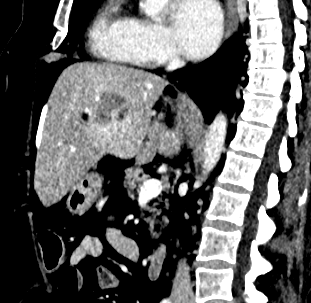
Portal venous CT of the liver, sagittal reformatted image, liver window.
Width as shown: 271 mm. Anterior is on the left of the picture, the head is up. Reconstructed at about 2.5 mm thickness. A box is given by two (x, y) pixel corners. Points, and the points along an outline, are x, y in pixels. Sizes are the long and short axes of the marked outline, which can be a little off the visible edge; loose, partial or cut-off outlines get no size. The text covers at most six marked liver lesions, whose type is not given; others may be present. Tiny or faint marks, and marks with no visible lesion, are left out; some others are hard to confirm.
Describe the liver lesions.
Round hypoattenuating lesion in the left liver lobe, about 32 x 30 mm.
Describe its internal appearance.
Its attenuation is about 70 HU; the adjacent liver is about 100 HU. It enhances unevenly, from about 50 to 105 HU.
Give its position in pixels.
Its outline runs through (104, 92) (113, 92) (119, 94) (124, 98) (125, 106) (127, 110) (122, 120) (106, 124) (99, 123) (95, 120) (95, 106) (100, 95).